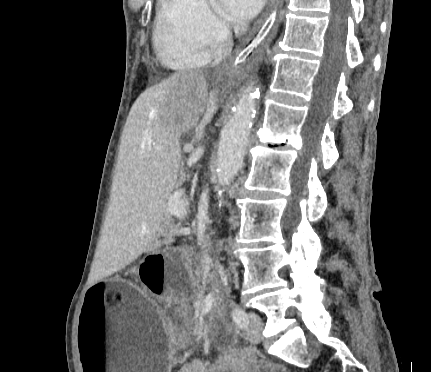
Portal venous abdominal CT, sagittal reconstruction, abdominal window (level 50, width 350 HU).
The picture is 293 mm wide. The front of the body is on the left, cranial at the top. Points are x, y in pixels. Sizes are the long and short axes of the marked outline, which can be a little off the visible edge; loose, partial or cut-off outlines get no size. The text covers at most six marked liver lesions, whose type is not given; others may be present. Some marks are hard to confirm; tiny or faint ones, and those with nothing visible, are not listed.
Description: A hypoattenuating mass is seen in the liver; it measures about 44 by 28 mm on this plane. It is hypoattenuating to the liver parenchyma by about 30 HU (85 versus 115 HU).
Summary: Hypoattenuating mass in the liver, up to 4.4 cm here.